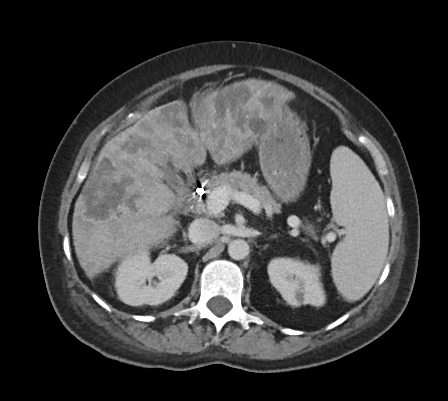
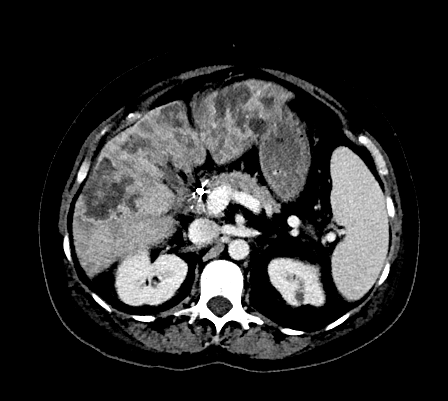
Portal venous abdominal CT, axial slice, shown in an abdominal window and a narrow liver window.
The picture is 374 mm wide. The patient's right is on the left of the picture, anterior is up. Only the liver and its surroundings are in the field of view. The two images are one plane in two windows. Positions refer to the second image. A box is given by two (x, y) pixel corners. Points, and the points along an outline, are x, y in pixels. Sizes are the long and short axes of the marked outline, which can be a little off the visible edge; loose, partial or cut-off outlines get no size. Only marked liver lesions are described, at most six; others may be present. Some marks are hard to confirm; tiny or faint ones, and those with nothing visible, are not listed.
This slice shows at least five marked areas, which belong to at least three liver lesions. (1a) Large hypoattenuating part in the left liver lobe, at (260, 117). (2) 53 x 48 mm round hypoattenuating lesion in the right hepatic lobe, within (82, 158)-(139, 219). (1b) Mildly hypoattenuating part mainly in the left lobe, subcapsular, at (188, 150). (1c) Poorly enhancing, hypoattenuating part, 24 x 14 mm, in the liver, within (121, 136)-(149, 153). (3) Hypoattenuating lesion, in the right hepatic lobe, at (84, 224).